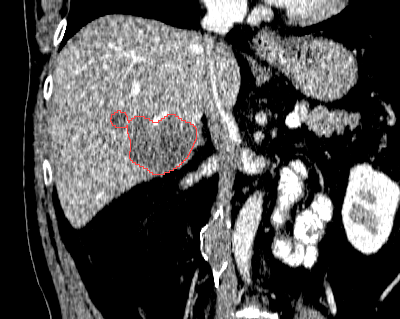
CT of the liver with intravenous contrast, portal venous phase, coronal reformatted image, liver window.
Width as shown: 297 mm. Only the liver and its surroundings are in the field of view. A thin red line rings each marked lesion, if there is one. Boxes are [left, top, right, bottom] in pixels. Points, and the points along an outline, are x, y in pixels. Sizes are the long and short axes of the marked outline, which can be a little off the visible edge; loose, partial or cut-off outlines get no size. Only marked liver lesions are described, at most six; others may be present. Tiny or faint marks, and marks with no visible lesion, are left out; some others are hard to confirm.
{"findings": "A lobulated hypoattenuating, poorly enhancing mass is seen in the right liver lobe; it measures about 6.4 x 4.5 cm overall on this plane.", "appearance": "It is hypoattenuating to the liver parenchyma by about 30 HU (55 versus 85 HU). It could be a cluster of lesions or two adjacent lesions that have merged.", "impression": "Lobulated hypoattenuating, poorly enhancing mass, 6.4 cm, in the right liver lobe."}